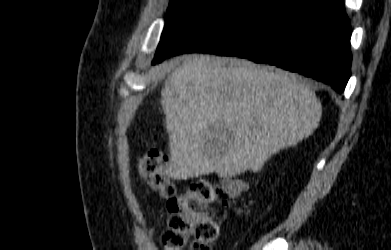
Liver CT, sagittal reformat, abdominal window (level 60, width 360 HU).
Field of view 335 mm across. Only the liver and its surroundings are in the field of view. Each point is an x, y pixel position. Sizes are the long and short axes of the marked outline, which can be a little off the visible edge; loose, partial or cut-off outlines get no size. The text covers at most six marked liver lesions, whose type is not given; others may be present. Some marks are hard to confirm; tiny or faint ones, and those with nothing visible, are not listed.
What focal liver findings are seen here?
There is a hypoattenuating mass in the right liver lobe, measuring about 3.7 x 3.0 cm.
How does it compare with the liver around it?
Its attenuation is about 45 HU; the adjacent liver is about 75 HU.